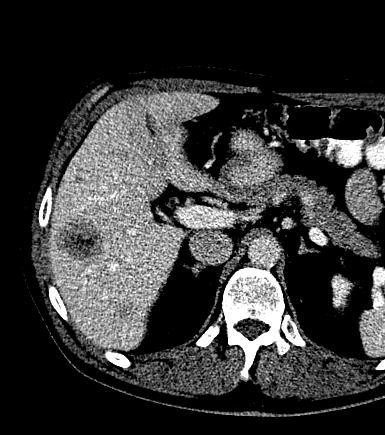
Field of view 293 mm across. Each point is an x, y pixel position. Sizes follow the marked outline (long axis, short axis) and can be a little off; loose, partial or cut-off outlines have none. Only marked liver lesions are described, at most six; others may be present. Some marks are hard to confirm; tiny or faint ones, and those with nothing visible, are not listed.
Portal venous liver CT, transverse slice, narrow liver window (level 90, width 180 HU).
FINDINGS: Two focal liver lesions are marked on this slice. (1) Round hypoattenuating lesion, 3.6 x 3.1 cm, in the right liver lobe, at (80, 239). (2) 1.4 x 1.3 cm rounded hypoattenuating lesion in the right lobe, toward the back, at (124, 310). Lesion 1's attenuation is about 65 HU; the adjacent liver is about 110 HU. It is partially enhancing, ranging from about 20 to 95 HU.
Impression: Two liver lesions in the right lobe, the largest 3.6 cm on this slice.